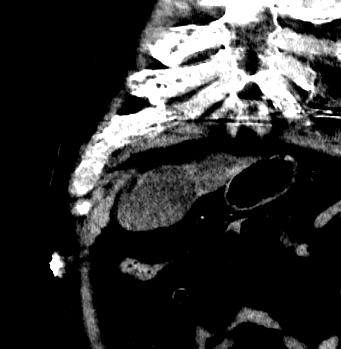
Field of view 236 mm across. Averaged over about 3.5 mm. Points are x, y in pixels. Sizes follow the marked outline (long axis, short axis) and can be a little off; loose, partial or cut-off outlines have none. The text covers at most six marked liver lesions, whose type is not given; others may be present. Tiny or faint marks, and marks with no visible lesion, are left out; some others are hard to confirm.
CT abdomen, coronal reconstruction, liver window.
Description: A large lobulated lesion is seen in the liver. It may consist of adjoining lesions. It lies at (164, 196).
Impression: Large lobulated lesion in the liver.